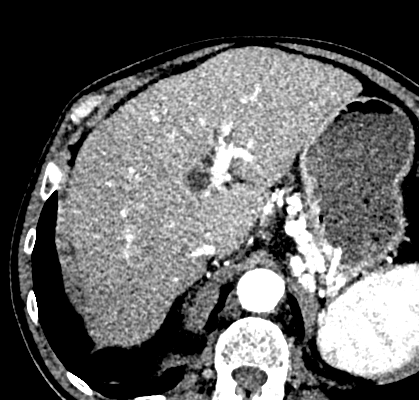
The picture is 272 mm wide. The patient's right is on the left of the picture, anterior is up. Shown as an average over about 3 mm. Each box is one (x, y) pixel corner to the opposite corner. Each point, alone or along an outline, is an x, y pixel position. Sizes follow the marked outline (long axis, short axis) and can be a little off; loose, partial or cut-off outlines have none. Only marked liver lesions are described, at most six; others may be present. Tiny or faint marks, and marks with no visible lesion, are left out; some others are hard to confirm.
Liver CT, transverse slice, liver window.
FINDINGS: A hypoattenuating lesion is seen in the liver; it measures about 16 x 15 mm on this slice. It measures about 10 HU against about 65 HU in the liver around it. Its margin is well defined. It lies within (186, 168) to (209, 190).
Summary: Hypoattenuating lesion in the liver, 1.6 cm on this slice.